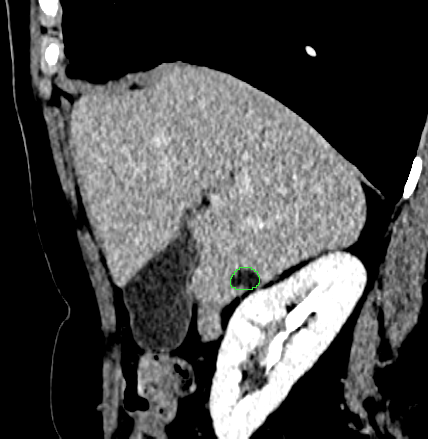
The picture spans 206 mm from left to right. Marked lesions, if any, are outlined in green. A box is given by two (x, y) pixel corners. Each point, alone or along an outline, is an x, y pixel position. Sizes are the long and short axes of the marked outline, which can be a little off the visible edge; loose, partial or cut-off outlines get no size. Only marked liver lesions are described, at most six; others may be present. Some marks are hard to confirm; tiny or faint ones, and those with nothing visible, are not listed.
CT abdomen, sagittal reformat, liver window.
On this image: Ovoid hypoattenuating lesion in the right lobe, about 14 by 10 mm. It measures about 10 HU against about 85 HU in the liver around it. It is well circumscribed.
Summary: Ovoid hypoattenuating lesion in the right lobe, 1.4 cm on this plane.